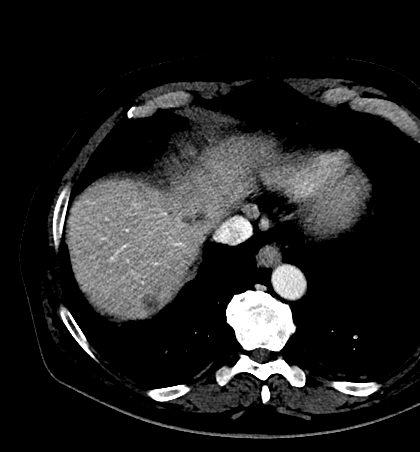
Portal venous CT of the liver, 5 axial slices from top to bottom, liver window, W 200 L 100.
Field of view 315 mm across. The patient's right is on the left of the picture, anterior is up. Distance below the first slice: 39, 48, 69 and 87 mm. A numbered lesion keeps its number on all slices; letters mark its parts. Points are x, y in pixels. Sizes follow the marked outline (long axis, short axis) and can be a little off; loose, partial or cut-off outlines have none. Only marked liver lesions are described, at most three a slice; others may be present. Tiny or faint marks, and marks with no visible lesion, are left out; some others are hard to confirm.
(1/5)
At least two marked liver lesions are seen on this slice. (1) Rounded hypoattenuating lesion, 12 by 10 mm, in the right hepatic lobe, toward the back, at (150, 302). (2) 8 by 6 mm hypoattenuating lesion in the liver, at (200, 216). At this size, lesion 2 is too small to characterize. Lesion 1 measures about 65 HU against about 100 HU in the liver around it.
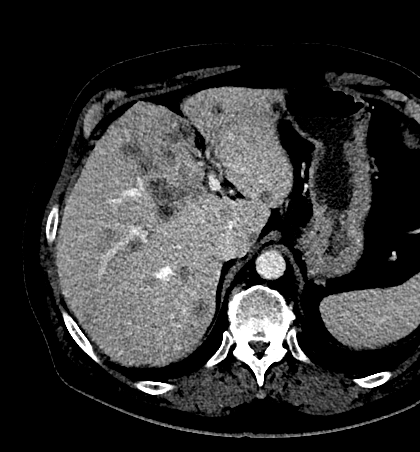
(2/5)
This slice shows at least eight marked liver lesions. (3) Large hypoattenuating lesion, in the liver, at (171, 187). (4) 11 by 10 mm hypoattenuating focal lesion in the right lobe, toward the back, at (200, 309). (5) 11 by 9 mm hypoattenuating lesion in the right lobe, at (134, 245). Lesion 3 measures about 85 HU against about 110 HU in the liver around it. It shows heterogeneous contrast enhancement, from about 50 to 110 HU.
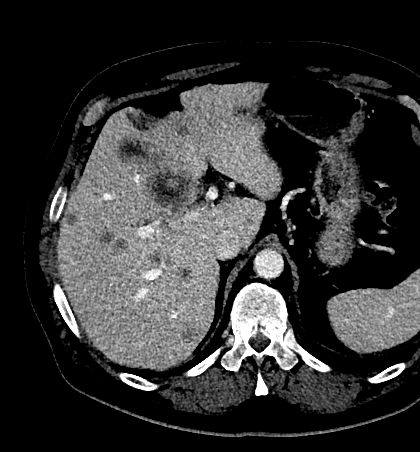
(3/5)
There are eight marked areas on this slice; they are parts of seven liver lesions. (3a) Lobulated hypoattenuating part in the liver, 70 by 36 mm overall, at (171, 190). (6) Round hypoattenuating focal lesion, 11 by 9 mm, in the right liver lobe, at (107, 237). (7) Hypoattenuating lesion, 9 mm, in the right hepatic lobe, at (70, 218). At this size, lesion 7 is too small to characterize. Part 3a is hypoattenuating to the liver parenchyma by about 35 HU (70 versus 105 HU). It is partially enhancing, ranging from about 30 to 100 HU.
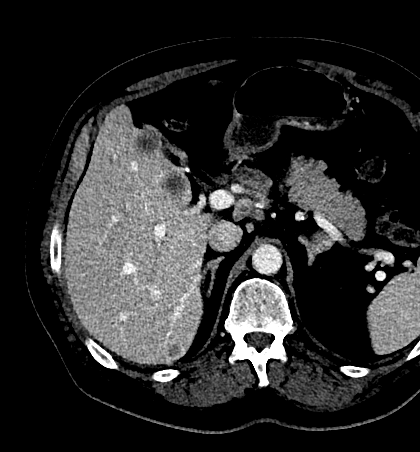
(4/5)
This slice shows three marked areas, which belong to two liver lesions. (3a) Hypoattenuating part, in the liver, at (176, 185). It is larger on the slices above. (3b) Round hypoattenuating, poorly enhancing part, in the liver, at (147, 144). It is larger on the slices above. (8) 10 by 9 mm rounded hypoattenuating lesion in the right liver lobe, posteriorly, at (174, 351). Part 3a measures about 60 HU against about 115 HU in the liver around it.
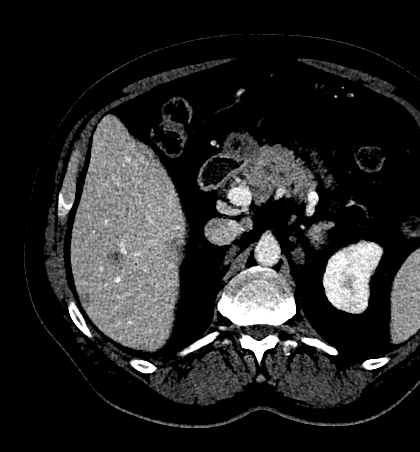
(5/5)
Three marked liver lesions are seen on this slice. (9) Rounded hypoattenuating focal lesion, 10 by 9 mm, in the right liver lobe, at (115, 257). (10) 10 by 8 mm hypoattenuating lesion in the right liver lobe, at (175, 246). (11) Hypoattenuating focal lesion, in the right lobe, toward the back, at (86, 299). This slice passes near its lower end. Lesion 9 is hypoattenuating to the liver parenchyma by about 45 HU (70 versus 115 HU).
Summary: More than 15 liver lesions are marked in the scan in both lobes.